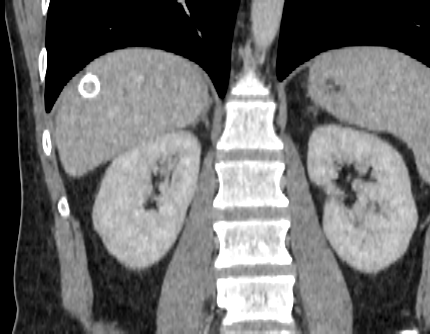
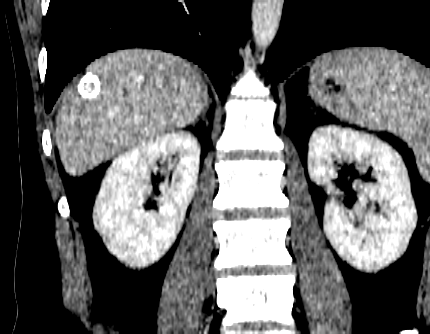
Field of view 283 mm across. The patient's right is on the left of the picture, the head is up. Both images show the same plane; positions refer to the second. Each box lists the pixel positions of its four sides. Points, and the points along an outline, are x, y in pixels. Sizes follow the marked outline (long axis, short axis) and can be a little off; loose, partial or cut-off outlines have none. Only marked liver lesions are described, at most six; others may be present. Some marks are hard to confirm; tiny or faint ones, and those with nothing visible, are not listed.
Portal venous liver CT, coronal reconstruction, shown in an abdominal window and a narrow liver window.
FINDINGS: A hyperattenuating focal lesion is seen in the right lobe; it measures about 15 x 13 mm on this plane. It measures about 155 HU against about 95 HU in the liver around it. A markedly hyperattenuating focus of over 300 HU lies within it at (87, 78). Position: left=79, top=76, right=98, bottom=96.
Conclusion: Hyperattenuating focal lesion in the right lobe, up to 1.5 cm here.